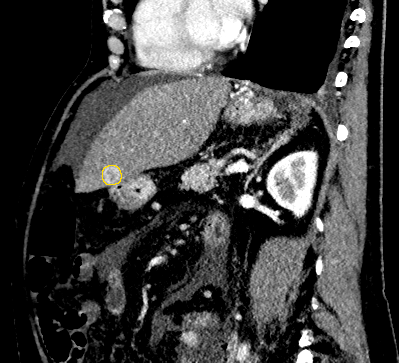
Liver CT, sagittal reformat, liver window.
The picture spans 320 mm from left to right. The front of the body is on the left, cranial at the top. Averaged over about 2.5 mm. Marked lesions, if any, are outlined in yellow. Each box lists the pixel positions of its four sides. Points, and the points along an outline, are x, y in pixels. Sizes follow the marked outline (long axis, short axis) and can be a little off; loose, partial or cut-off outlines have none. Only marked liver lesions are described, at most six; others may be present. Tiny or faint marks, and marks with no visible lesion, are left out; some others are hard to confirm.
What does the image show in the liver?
A round hyperattenuating lesion is seen in the left lobe; it measures about 15 by 15 mm on this plane.
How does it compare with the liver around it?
It measures about 90 HU against about 55 HU in the liver around it.